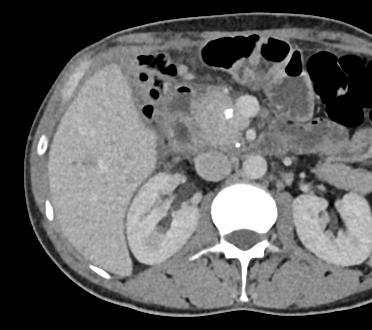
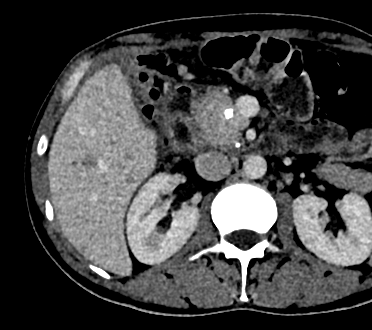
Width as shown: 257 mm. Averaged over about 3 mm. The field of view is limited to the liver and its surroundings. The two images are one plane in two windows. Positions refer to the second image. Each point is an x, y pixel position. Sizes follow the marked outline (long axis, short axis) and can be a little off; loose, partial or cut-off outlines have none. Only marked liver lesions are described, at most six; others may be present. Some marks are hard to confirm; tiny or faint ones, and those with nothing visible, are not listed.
Abdominal CT with intravenous contrast, portal venous phase, transverse slice, shown in an abdominal window and a narrow liver window.
{"findings": "There is a hypoattenuating lesion in the right liver lobe, measuring about 12 x 10 mm.", "appearance": "It measures about 80 HU against about 110 HU in the liver around it.", "position": "(89, 161).", "impression": "Hypoattenuating lesion, 1.2 cm, in the right liver lobe."}